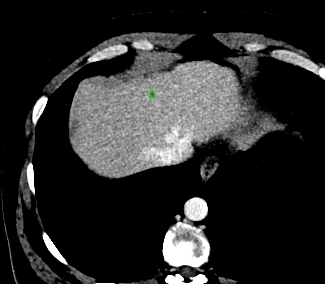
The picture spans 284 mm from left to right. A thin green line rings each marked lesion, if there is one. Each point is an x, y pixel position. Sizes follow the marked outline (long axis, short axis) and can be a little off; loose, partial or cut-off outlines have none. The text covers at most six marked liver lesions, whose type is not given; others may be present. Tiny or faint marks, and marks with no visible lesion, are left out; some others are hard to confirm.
Liver CT with intravenous contrast, portal venous phase, transverse slice, liver window.
On this image: There is a hypoattenuating focal lesion in the left hepatic lobe, measuring about 7 mm. At this size it is too small to characterize.
Summary: Hypoattenuating focal lesion in the left hepatic lobe, 7 mm on this slice.